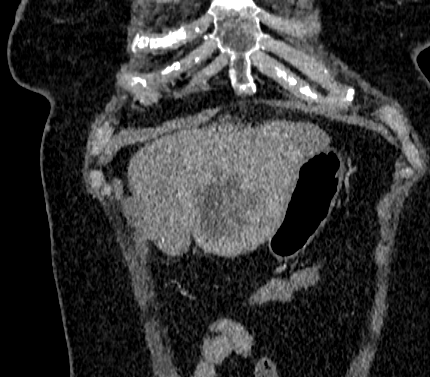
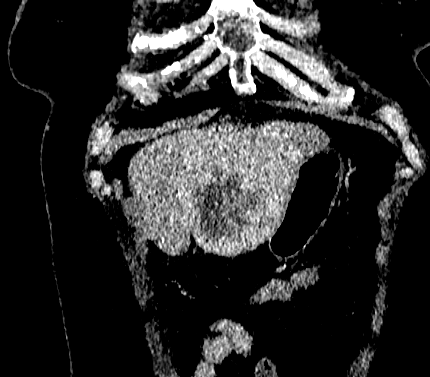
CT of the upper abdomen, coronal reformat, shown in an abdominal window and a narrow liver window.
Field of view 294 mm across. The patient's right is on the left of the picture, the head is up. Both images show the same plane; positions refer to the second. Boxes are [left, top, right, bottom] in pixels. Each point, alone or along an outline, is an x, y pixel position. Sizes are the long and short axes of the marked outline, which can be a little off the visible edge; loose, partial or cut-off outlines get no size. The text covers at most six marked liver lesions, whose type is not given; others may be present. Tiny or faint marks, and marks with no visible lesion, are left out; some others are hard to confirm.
Description: Hypoattenuating lesion in the left liver lobe, about 51 by 43 mm. It measures about 30 HU against about 70 HU in the liver around it. It is heterogeneous, ranging from about 0 to 70 HU. Location on the image: [194, 170, 260, 243].
Conclusion: Hypoattenuating lesion, 5.1 cm, in the left liver lobe.